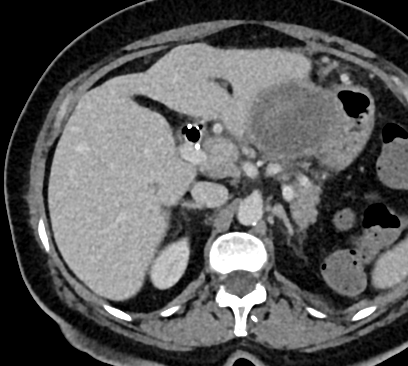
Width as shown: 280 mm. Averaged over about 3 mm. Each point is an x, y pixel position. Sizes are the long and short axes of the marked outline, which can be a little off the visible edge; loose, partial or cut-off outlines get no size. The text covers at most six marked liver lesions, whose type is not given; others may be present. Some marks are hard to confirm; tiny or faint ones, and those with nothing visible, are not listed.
Abdominal CT, portal venous phase, axial image, soft-tissue window, W 360 L 60.
Two focal liver lesions are marked on this slice. (1) 6.3 x 5.1 cm poorly enhancing, hypoattenuating mass mostly in the left hepatic lobe, at (291, 117). (2) Hypoattenuating lesion, in the right hepatic lobe, at (156, 186). This slice passes near its lower end. Lesion 1 measures about 45 HU against about 110 HU in the liver around it.